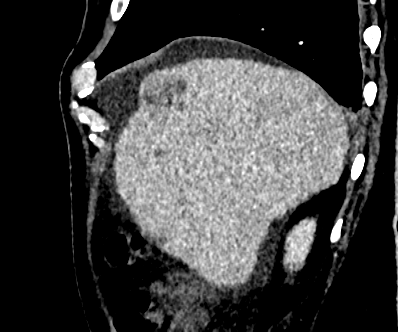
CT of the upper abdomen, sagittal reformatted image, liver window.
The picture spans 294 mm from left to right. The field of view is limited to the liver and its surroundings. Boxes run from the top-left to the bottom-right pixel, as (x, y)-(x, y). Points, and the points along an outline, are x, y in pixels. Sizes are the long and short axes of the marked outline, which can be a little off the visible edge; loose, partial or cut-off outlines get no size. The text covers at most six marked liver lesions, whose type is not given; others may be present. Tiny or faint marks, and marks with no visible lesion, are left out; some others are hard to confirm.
This plane shows two marked liver lesions. (1) Hypoattenuating mass, 34 x 27 mm, in the right hepatic lobe, outline (167, 77) (175, 77) (176, 79) (181, 79) (185, 81) (185, 88) (180, 96) (180, 101) (183, 104) (181, 110) (160, 110) (153, 105) (148, 105) (142, 98) (144, 85) (148, 81) (166, 79). (2) 8 x 6 mm hypoattenuating lesion in the right hepatic lobe, outline (159, 236) (166, 237) (166, 240) (163, 243) (158, 243) (156, 241) (156, 237). Lesion 1's attenuation is about 60 HU; the adjacent liver is about 85 HU. It is heterogeneous, ranging from about 30 to 85 HU.